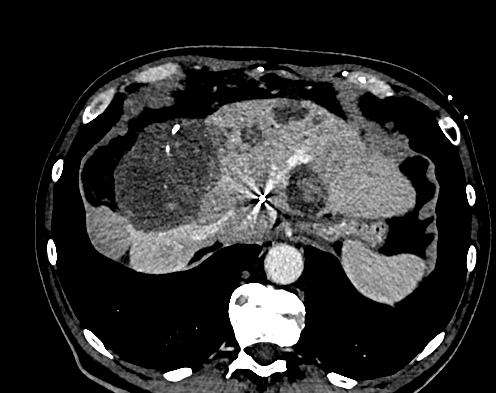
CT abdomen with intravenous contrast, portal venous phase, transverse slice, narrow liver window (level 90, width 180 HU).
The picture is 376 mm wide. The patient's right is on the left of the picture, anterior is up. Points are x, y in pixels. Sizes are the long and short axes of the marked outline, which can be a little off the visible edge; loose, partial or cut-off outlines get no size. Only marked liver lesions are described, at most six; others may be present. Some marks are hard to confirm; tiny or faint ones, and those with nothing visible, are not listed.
On this image: Five focal liver lesions are marked on this slice. (1) Large poorly enhancing, hypoattenuating mass, in the liver, at (160, 185). (2) 39 x 31 mm hypoattenuating mass in the left lobe, at (306, 192). (3) Hypoattenuating lesion in the left lobe, subcapsular, at (294, 107). (4) 19 x 17 mm round hypoattenuating, poorly enhancing lesion in the left hepatic lobe, at (252, 135). (5) Hypoattenuating focal lesion in the left lobe, at (316, 121). This slice passes near its lower end. Lesion 1 is hypoattenuating to the liver parenchyma by about 60 HU (45 versus 105 HU).
IMPRESSION: Five liver lesions on this slice. All are hypoattenuating to the liver.